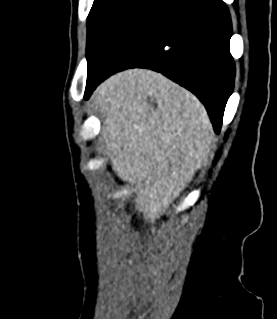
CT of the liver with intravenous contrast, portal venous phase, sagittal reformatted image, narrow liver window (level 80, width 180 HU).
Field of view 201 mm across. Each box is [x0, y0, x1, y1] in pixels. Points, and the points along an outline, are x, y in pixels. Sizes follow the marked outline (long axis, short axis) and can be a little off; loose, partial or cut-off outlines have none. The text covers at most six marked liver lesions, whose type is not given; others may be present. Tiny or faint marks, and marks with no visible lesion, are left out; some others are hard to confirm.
- Findings: Oval hypoattenuating lesion in the right lobe, about 11 x 6 mm.
- Appearance: Its attenuation is about 65 HU; the adjacent liver is about 95 HU.
- Position: [146, 96, 157, 109].
- Impression: Oval hypoattenuating lesion, 1.1 cm, in the right lobe.